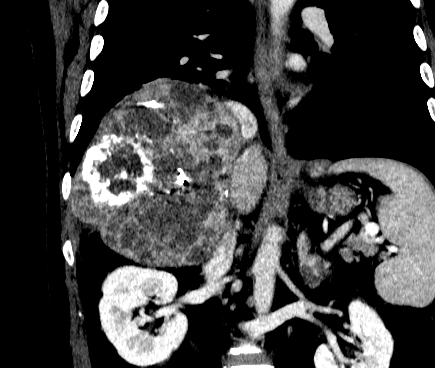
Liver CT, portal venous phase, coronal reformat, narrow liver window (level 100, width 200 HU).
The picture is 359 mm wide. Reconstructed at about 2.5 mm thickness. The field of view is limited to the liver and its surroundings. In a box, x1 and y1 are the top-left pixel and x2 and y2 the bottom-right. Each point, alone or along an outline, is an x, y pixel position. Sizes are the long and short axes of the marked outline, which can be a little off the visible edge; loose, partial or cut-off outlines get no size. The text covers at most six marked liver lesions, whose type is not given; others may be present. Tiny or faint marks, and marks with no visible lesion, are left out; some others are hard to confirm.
Description: A large heterogeneous lesion is seen mainly in the right lobe, abutting the liver capsule. Its outline is notched, as when neighboring lesions touch. It contains markedly hyperattenuating material (over 500 HU) at (94, 153). Location on the image: (148, 178).
Impression: Large heterogeneous lesion mainly in the right lobe on this plane.